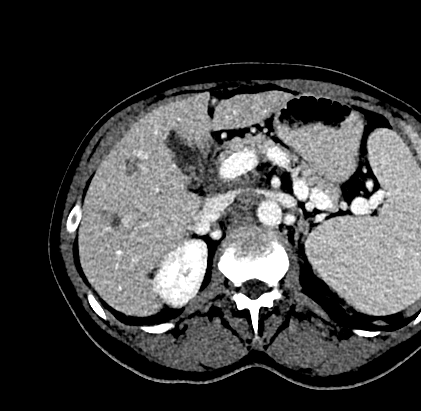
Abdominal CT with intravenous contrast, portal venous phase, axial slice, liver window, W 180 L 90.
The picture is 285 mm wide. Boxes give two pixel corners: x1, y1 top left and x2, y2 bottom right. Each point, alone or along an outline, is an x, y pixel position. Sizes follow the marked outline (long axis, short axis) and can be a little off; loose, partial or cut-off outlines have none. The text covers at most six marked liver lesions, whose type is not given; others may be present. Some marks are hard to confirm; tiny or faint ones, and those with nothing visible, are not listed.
Findings: This slice shows two marked liver lesions. (1) 1.0 x 0.8 cm hypoattenuating, poorly enhancing lesion in the right liver lobe, outline 110,214 116,214 120,218 120,224 117,227 113,227 109,223 108,215. (2) Hypoattenuating focal lesion, in the right liver lobe, at (132, 168). Lesion 1's attenuation is about 55 HU; the adjacent liver is about 110 HU.
Summary: Multiple liver lesions in the right lobe.